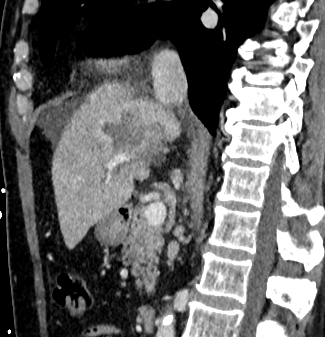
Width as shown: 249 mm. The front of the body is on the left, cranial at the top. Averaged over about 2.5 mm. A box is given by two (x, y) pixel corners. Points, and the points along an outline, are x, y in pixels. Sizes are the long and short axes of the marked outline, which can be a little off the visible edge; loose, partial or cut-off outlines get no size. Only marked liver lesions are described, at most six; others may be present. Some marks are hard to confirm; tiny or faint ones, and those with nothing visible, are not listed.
Portal venous CT of the liver, sagittal reconstruction, soft-tissue window.
FINDINGS: A hypoattenuating lesion is seen mainly in the left lobe. Its attenuation is about 65 HU; the adjacent liver is about 100 HU. It enhances only in part, measuring from about 35 to 105 HU. Location on the image: (141, 143).
IMPRESSION: Hypoattenuating lesion mainly in the left lobe.